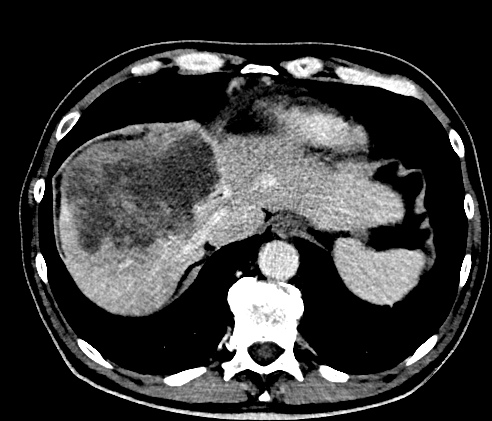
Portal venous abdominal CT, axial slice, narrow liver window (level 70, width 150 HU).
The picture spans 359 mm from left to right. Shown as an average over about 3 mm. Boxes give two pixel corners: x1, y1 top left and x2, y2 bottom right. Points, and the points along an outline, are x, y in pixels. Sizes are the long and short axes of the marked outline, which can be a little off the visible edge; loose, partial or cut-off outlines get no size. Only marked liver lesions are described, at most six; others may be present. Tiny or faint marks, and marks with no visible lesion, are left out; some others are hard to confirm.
A poorly enhancing, hypoattenuating lesion is seen mainly in the right lobe; it measures about 12.1 x 9.5 cm on this slice. It measures about 40 HU against about 90 HU in the liver around it. Its bounding box is x1=65 y1=130 x2=219 y2=253.